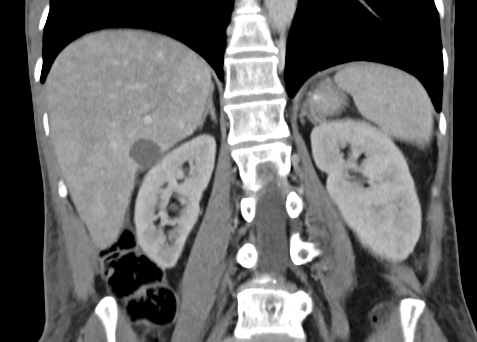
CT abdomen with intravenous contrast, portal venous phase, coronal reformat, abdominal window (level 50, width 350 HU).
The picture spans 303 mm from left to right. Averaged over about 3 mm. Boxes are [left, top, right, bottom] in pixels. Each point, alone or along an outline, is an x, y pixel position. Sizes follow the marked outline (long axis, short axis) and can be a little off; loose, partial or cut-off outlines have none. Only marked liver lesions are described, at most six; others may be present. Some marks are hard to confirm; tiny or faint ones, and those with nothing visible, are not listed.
This plane shows a round hypoattenuating focal lesion in the right liver lobe, about 2.0 x 1.7 cm. It is hypoattenuating to the liver parenchyma by about 65 HU (30 versus 95 HU). It is well defined. Its outline runs through 139,139 152,140 159,147 160,157 155,163 139,164 133,160 130,155 130,148 133,143.